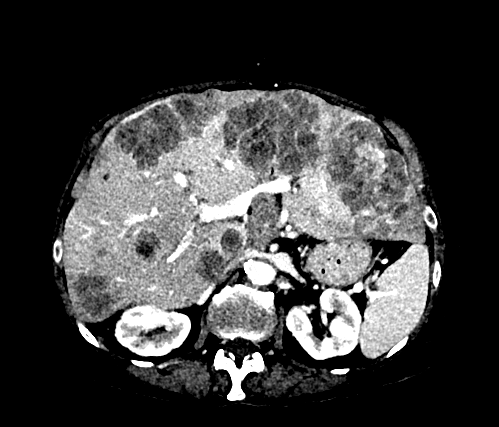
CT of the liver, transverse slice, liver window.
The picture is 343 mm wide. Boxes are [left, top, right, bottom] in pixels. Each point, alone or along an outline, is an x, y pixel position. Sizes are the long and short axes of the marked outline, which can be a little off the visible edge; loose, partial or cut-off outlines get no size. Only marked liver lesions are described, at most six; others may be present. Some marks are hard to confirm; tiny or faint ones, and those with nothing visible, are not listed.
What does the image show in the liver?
This slice shows six marked areas, which belong to two liver lesions. (1a) Hypoattenuating part mostly in the left hepatic lobe, 14.8 x 6.2 cm overall, within [222, 92, 410, 236]. (1b) Hypoattenuating part, 7.5 x 3.6 cm, in the liver, within [114, 95, 217, 168]. (2) 3.3 x 2.5 cm oval hypoattenuating lesion in the right lobe, toward the back, within [73, 274, 115, 318]. (1c) Hypoattenuating part, 2.1 x 1.7 cm, in the liver, within [199, 252, 223, 280]. (1d) Round hypoattenuating part, 1.9 x 1.6 cm, in the right hepatic lobe, within [136, 232, 159, 257]. (1e) Round hypoattenuating part, 1.8 x 1.5 cm, in the liver, within [221, 230, 242, 255].
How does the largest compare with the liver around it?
Part 1a's attenuation is about 100 HU; the adjacent liver is about 135 HU. It is heterogeneous, ranging from about 70 to 140 HU. Its outline is notched, as when neighboring lesions touch.